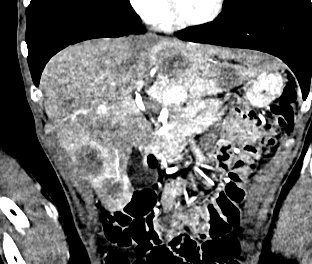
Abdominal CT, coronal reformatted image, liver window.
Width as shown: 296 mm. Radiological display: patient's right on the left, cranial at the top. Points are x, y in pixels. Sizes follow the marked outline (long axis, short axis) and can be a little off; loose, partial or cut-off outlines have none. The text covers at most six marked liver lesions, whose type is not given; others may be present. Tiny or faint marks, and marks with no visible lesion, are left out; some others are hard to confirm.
There are at least four marked areas on this plane; they are parts of at least three liver lesions. (1a) Lobulated hypoattenuating part, mostly in the left hepatic lobe, at (171, 62). (2) Round hypoattenuating lesion, 32 by 31 mm, in the right hepatic lobe, at (88, 161). (1b) 29 by 25 mm rounded hypoattenuating part in the left lobe, at (227, 76). (3) 24 by 22 mm round hypoattenuating lesion mostly in the right hepatic lobe, at (112, 189). Part 1a's attenuation is about 65 HU; the adjacent liver is about 95 HU. It may consist of adjoining lesions.